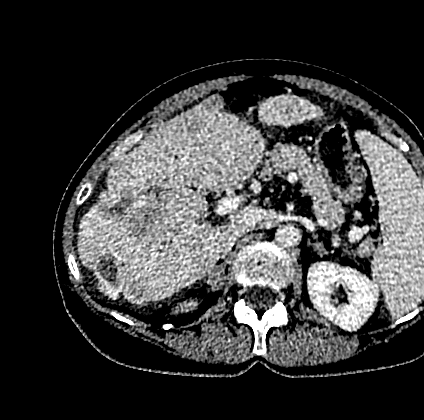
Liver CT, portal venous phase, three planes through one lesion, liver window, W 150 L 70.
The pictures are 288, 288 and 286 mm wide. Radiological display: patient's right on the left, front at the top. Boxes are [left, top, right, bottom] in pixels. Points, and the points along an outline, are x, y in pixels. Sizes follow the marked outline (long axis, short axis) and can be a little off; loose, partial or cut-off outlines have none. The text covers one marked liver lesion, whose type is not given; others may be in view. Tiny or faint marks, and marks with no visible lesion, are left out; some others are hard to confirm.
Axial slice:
There is an ovoid hypoattenuating lesion in the right liver lobe, measuring about 20 by 14 mm. Its attenuation is about 40 HU; the adjacent liver is about 95 HU. It is well defined. Position: [97, 256, 117, 283].
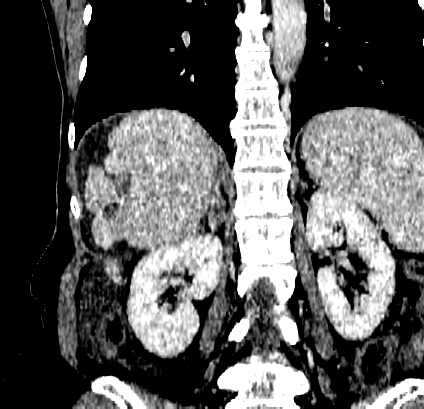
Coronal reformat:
14 by 11 mm. It lies within [102, 203, 118, 220].
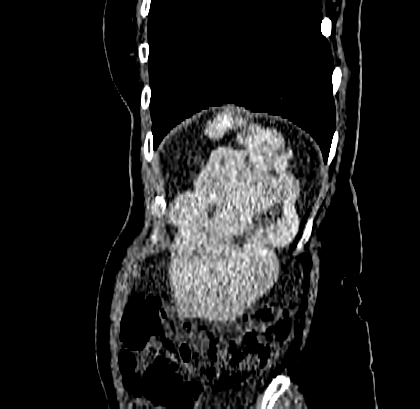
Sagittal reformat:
23 by 12 mm. It lies within [255, 203, 283, 225].
Summary: The lesion is 1.6 x 2.2 x 1.6 cm in extent (transverse x anteroposterior x craniocaudal), about 2.1 mL.